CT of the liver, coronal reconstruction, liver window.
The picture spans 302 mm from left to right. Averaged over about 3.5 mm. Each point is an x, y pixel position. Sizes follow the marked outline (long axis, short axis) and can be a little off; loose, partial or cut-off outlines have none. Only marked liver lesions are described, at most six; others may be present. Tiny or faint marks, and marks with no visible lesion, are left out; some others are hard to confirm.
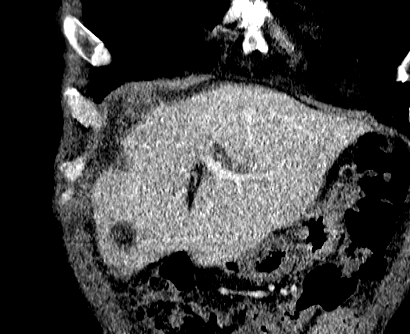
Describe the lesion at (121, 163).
Hypoattenuating lesion in the right liver lobe, about 13 x 12 mm. It measures about 50 HU against about 90 HU in the liver around it.
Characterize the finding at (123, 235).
Hypoattenuating lesion in the right hepatic lobe, about 24 x 21 mm. Its attenuation is about 30 HU; the adjacent liver is about 85 HU.